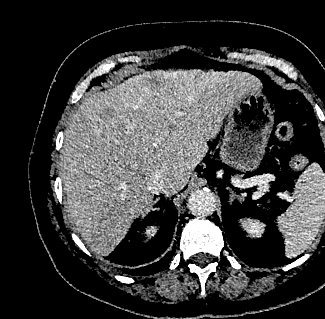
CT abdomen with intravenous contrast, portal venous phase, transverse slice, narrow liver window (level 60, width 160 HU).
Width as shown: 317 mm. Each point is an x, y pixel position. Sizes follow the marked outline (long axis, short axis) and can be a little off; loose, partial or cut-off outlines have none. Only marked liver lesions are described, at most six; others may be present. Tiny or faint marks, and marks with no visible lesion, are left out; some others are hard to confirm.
Findings: This slice shows a hypoattenuating lesion in the left liver lobe, about 12 by 9 mm. It measures about 55 HU against about 80 HU in the liver around it. Position: (153, 80).
Conclusion: Hypoattenuating lesion in the left liver lobe, 1.2 cm on this slice.